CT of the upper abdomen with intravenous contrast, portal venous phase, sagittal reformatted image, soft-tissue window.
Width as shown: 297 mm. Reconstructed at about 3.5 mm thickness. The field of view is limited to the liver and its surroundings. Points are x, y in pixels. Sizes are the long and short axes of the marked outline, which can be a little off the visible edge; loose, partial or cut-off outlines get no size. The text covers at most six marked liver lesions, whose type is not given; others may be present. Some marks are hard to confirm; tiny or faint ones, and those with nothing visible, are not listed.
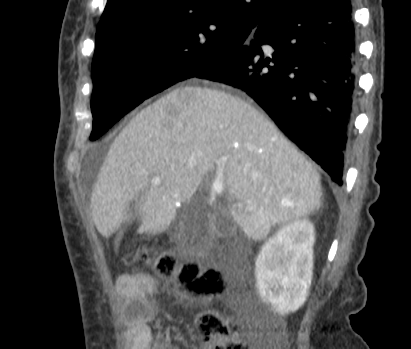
Description: At least two marked liver lesions are seen on this plane. (1) 24 by 12 mm hypoattenuating lesion in the liver, at (173, 109). (2) Hyperattenuating lesion, in the right liver lobe, toward the back, at (289, 204). Lesion 1 measures about 80 HU against about 100 HU in the liver around it.
Summary: Multiple liver lesions, up to 2.4 cm here.